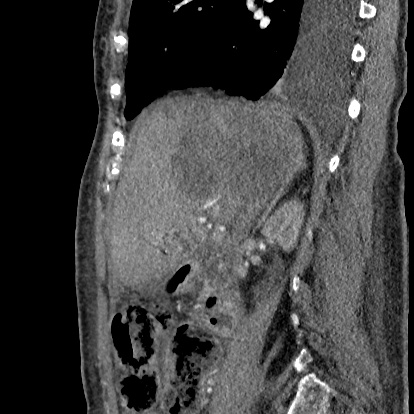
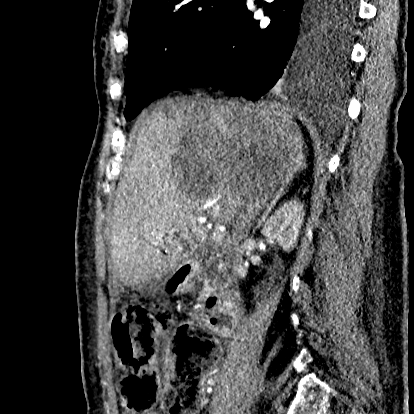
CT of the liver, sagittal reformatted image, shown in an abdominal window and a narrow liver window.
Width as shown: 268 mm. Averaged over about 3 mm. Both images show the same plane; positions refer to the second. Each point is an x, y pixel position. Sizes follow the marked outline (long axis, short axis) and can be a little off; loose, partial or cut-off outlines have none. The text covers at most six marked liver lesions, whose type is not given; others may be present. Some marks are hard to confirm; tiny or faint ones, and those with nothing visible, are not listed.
FINDINGS: A large lobulated lesion is seen mainly in the right lobe. It may consist of adjoining lesions. Position: (247, 162).
IMPRESSION: Large lobulated lesion mainly in the right lobe.